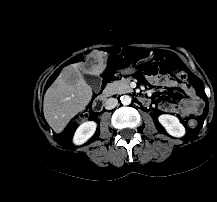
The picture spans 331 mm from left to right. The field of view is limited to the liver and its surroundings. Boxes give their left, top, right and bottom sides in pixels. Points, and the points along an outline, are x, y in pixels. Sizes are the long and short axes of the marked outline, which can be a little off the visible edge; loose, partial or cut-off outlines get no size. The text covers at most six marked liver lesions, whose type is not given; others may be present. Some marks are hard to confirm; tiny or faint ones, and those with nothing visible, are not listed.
Liver CT, portal venous phase, axial image, liver window.
Findings: One marked liver lesion appears as two separate parts on this slice. (1a) Hypoattenuating part, in the liver, at (94, 60). (1b) 31 by 29 mm rounded slightly hypoattenuating part in the right lobe, outline (69, 67) (74, 69) (77, 72) (78, 72) (78, 73) (80, 75) (80, 77) (77, 82) (73, 85) (69, 85) (68, 84) (66, 84) (61, 79) (61, 76) (63, 74) (65, 69). Part 1a is hypoattenuating to the liver parenchyma by about 25 HU (60 versus 85 HU).